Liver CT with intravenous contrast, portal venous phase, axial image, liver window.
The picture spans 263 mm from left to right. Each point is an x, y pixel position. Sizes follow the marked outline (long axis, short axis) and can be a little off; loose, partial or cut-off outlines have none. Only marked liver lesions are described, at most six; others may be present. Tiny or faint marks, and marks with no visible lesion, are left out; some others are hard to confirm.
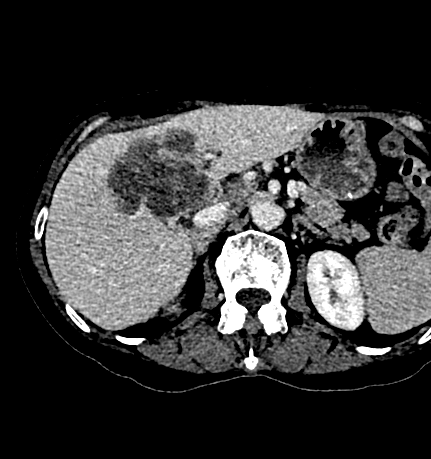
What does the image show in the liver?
A hypoattenuating mass lesion is seen in the liver; it measures about 64 x 58 mm on this slice.
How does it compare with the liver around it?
It measures about 45 HU against about 100 HU in the liver around it. It is partially enhancing, ranging from about 25 to 80 HU.